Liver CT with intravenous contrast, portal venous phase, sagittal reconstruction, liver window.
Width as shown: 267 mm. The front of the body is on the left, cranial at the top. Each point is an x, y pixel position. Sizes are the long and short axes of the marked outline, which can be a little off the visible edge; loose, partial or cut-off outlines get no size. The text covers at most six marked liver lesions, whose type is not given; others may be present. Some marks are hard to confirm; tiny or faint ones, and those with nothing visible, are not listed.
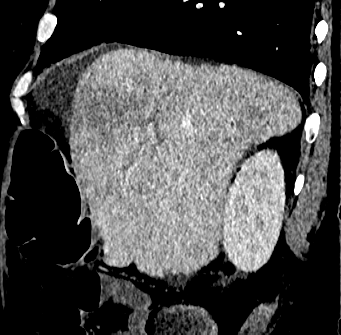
There is a large faintly hypoattenuating lesion in the liver. It is hypoattenuating to the liver parenchyma by about 15 HU (55 versus 70 HU). It may consist of adjoining lesions. Location on the image: (103, 108).